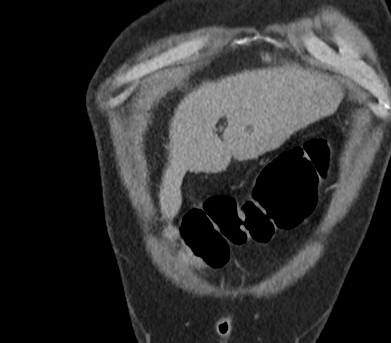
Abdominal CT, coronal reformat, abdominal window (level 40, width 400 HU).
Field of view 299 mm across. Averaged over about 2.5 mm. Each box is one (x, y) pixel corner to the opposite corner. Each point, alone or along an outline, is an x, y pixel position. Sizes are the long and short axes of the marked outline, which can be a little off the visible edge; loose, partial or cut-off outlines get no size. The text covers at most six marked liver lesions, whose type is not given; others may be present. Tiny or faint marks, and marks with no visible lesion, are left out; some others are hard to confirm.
On this image: There is a hypoattenuating focal lesion in the left hepatic lobe, measuring about 8 mm. At this size it is too small to characterize. Its outline runs through 248,124 250,124 253,128 250,133 245,131 245,127.
Summary: Hypoattenuating focal lesion, 8 mm, in the left hepatic lobe.